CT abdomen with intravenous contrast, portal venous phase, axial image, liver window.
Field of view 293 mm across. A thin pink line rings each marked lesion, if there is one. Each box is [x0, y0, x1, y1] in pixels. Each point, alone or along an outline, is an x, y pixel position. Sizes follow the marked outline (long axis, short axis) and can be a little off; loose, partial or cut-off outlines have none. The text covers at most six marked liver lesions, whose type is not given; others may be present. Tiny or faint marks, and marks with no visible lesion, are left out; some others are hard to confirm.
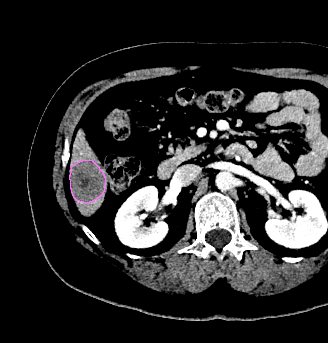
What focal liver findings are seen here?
There is a rounded hypoattenuating mass in the right lobe, abutting the liver capsule, measuring about 37 x 32 mm.
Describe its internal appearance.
It measures about 50 HU against about 75 HU in the liver around it.